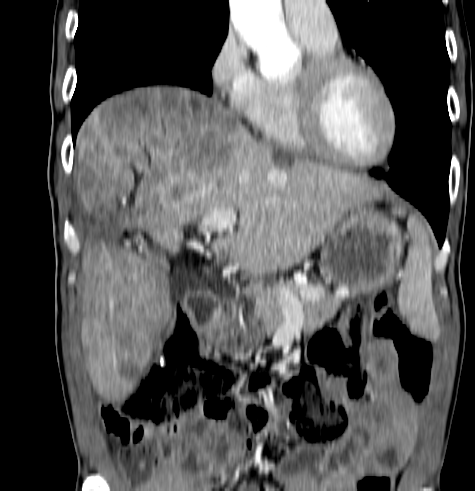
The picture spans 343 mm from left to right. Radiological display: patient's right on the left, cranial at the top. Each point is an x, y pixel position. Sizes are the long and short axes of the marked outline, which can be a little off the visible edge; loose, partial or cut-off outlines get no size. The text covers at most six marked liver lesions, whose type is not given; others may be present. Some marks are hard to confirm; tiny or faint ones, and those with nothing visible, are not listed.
CT abdomen, coronal reconstruction, liver window, W 200 L 70.
FINDINGS: There are at least four marked areas on this plane; they are parts of at least three liver lesions. (1a) Large hypoattenuating part in the liver, subcapsular, at (185, 137). (1b) Lobulated nearly isoattenuating part, in the right liver lobe, at (95, 180). (2) Hypoattenuating lesion, in the right lobe, at (129, 367). (3) Hypoattenuating focal lesion, 19 x 16 mm, in the left lobe, at (282, 157). Part 1a's attenuation is about 70 HU; the adjacent liver is about 90 HU. It may consist of adjoining lesions.
Summary: Multiple liver lesions in both lobes.